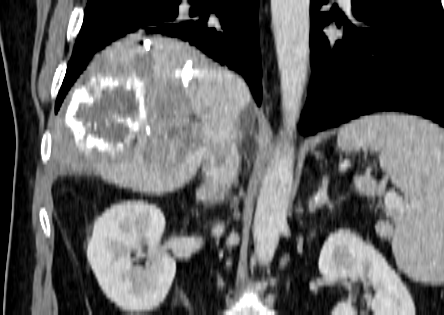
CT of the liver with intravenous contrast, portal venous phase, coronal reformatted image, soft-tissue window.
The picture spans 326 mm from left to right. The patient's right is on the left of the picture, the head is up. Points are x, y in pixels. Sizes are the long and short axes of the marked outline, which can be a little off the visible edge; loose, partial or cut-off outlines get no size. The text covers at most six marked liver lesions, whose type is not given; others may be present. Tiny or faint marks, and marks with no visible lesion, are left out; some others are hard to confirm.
{"findings": "Large heterogeneous lesion in the right lobe.", "appearance": "It is heterogeneous, ranging from about 35 to 225 HU. It contains markedly hyperattenuating material (over 300 HU).", "position": "It lies at (136, 125).", "impression": "Large heterogeneous lesion in the right lobe."}